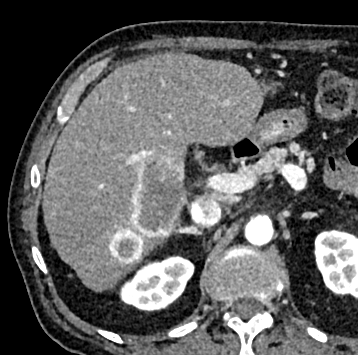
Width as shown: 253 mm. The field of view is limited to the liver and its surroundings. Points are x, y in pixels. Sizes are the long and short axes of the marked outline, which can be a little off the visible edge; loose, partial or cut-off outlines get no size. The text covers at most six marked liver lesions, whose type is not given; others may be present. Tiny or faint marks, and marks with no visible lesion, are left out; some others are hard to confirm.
Abdominal CT, transverse slice, soft-tissue window, W 350 L 50.
Two focal liver lesions are marked on this slice. (1) Lesion mostly in the right hepatic lobe, at (162, 194). This slice passes near its lower end. (2) Hypoattenuating lesion in the right lobe, posteriorly, at (126, 247).